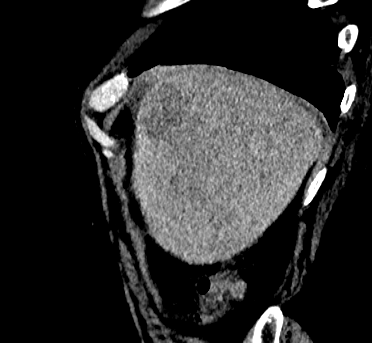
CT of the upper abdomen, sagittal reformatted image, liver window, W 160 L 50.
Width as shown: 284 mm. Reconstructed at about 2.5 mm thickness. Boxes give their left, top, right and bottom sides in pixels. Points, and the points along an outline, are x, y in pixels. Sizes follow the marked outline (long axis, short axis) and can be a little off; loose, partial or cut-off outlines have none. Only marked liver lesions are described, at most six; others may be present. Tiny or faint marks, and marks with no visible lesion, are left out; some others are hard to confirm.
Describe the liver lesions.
A heterogeneous mass is seen in the right hepatic lobe.
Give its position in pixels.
It lies at (166, 117).